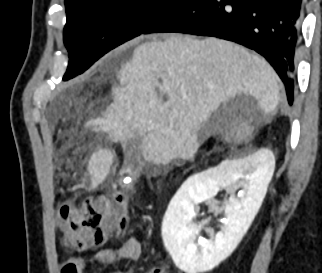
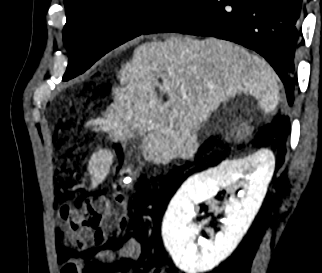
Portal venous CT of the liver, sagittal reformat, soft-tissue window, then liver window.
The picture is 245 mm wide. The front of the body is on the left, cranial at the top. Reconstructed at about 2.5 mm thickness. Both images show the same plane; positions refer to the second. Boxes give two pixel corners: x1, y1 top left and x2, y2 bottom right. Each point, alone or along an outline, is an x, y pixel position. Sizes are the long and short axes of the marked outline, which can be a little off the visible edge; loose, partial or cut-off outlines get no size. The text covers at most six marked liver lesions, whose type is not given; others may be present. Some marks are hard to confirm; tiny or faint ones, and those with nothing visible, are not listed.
On this image: A hypoattenuating lesion is seen in the right lobe, posteriorly, subcapsular. It measures about 45 HU against about 115 HU in the liver around it. It enhances only in part, measuring from about 15 to 75 HU. It is well circumscribed. Location on the image: (237, 117).
Impression: Hypoattenuating lesion in the right lobe on this plane.